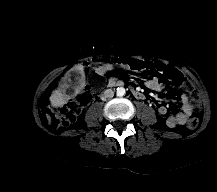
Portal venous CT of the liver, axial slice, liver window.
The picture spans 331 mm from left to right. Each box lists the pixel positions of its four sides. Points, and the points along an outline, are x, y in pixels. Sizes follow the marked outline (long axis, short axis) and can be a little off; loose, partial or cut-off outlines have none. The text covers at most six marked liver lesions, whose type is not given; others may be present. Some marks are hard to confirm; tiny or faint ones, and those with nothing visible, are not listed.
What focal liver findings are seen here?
This slice shows a hypoattenuating, poorly enhancing mass in the right lobe. This slice passes near its lower end.
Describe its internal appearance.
It measures about 60 HU against about 90 HU in the liver around it.
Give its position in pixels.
It lies at (73, 78).